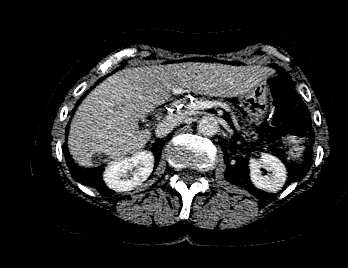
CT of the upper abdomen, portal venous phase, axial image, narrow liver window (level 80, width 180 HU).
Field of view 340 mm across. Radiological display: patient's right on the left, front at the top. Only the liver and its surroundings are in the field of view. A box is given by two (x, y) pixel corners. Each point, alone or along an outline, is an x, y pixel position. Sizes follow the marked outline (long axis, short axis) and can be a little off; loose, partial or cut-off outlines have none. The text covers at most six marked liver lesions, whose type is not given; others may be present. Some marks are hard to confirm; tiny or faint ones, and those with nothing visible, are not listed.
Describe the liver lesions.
This slice shows an oval hypoattenuating lesion in the right liver lobe, subcapsular, about 19 x 14 mm.
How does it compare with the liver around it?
It is hypoattenuating to the liver parenchyma by about 55 HU (40 versus 95 HU). It is well defined.
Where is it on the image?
Its outline runs through (95, 153) (103, 153) (107, 155) (109, 158) (109, 161) (105, 165) (100, 166) (94, 165) (91, 162) (91, 157).